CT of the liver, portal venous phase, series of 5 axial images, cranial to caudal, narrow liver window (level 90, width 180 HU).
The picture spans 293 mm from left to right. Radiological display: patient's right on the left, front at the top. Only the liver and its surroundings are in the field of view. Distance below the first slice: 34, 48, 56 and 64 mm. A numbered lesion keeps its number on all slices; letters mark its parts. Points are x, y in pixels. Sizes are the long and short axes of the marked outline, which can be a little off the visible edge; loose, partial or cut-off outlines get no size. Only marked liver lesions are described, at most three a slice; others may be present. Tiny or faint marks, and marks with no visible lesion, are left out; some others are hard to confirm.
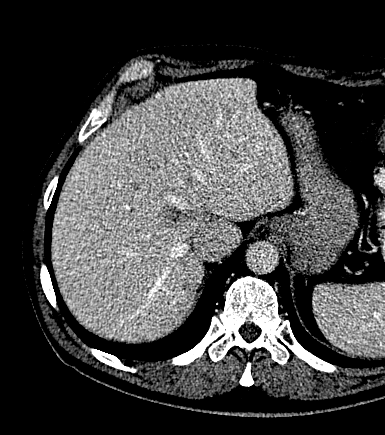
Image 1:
(1) This slice shows a round hypoattenuating lesion in the liver, about 14 x 13 mm. It is hypoattenuating to the liver parenchyma by about 40 HU (70 versus 110 HU). It lies at (171, 215).
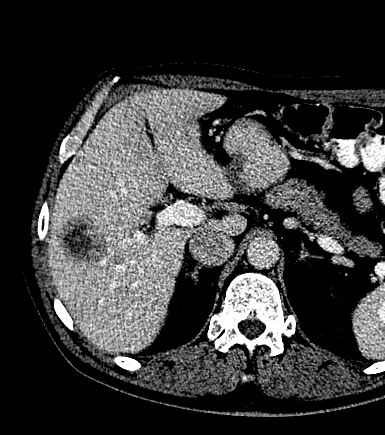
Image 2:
(2) This slice shows a hypoattenuating lesion in the right liver lobe, about 39 x 32 mm. Its attenuation is about 60 HU; the adjacent liver is about 110 HU. It is partially enhancing, ranging from about 20 to 95 HU.
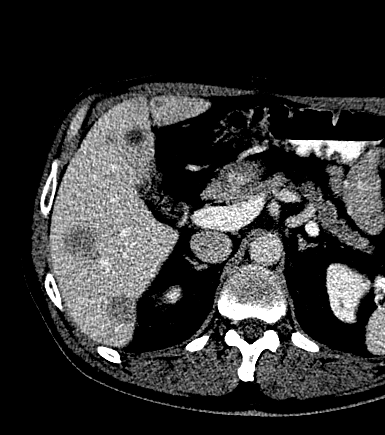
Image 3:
Three focal liver lesions are marked on this slice. (2) 29 x 24 mm hypoattenuating lesion in the right liver lobe, at (80, 241). (3) 23 x 20 mm round hypoattenuating lesion in the right liver lobe, posteriorly, at (120, 308). (4) 16 x 14 mm hypoattenuating, poorly enhancing focal lesion in the right liver lobe, toward the front, at (134, 138). Lesion 2's attenuation is about 75 HU; the adjacent liver is about 110 HU.
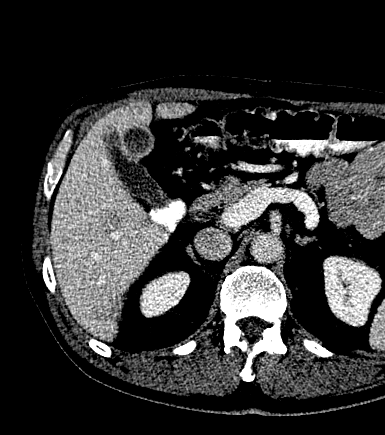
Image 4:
This slice shows at least two marked liver lesions. (4) 22 x 21 mm hypoattenuating, poorly enhancing lesion mainly in the right lobe, at (137, 141). (3) Hypoattenuating focal lesion in the right hepatic lobe, toward the back, at (115, 309). It is larger on the slices above. Lesion 4 measures about 35 HU against about 110 HU in the liver around it.
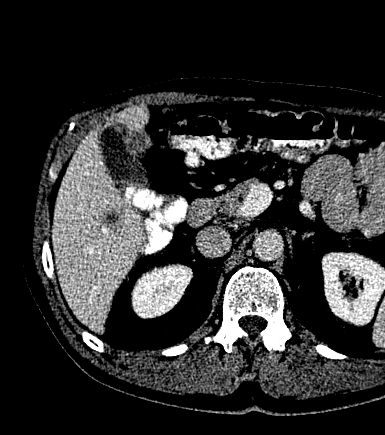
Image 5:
Two marked liver lesions are seen on this slice. (5) 16 x 15 mm rounded hypoattenuating focal lesion in the right hepatic lobe, at (112, 219). (4) Hypoattenuating, poorly enhancing lesion, in the right lobe, anteriorly, at (137, 141). It is larger on the slices above. Lesion 5 measures about 65 HU against about 110 HU in the liver around it.
Summary: Five marked liver lesions are seen on these slices. The largest spans 38 mm transverse, 38 mm anteroposterior and 37 mm craniocaudal, volume about 25 mL.